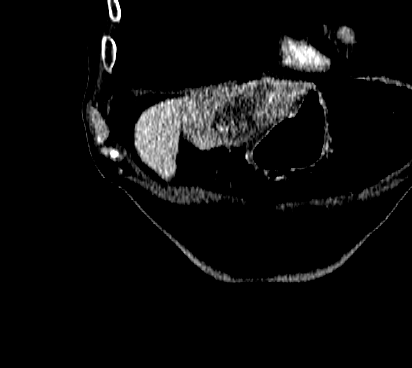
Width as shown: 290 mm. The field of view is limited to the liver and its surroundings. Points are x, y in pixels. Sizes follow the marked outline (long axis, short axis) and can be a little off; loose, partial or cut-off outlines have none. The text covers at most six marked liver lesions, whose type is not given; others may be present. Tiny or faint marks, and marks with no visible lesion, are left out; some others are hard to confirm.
Portal venous CT of the liver, coronal reformatted image, liver window.
On this image: There is a hypoattenuating lesion in the left liver lobe, measuring about 54 by 32 mm. It measures about 60 HU against about 100 HU in the liver around it. It is partially enhancing, ranging from about 30 to 95 HU.
Conclusion: Hypoattenuating lesion in the left liver lobe, up to 5.4 cm here.